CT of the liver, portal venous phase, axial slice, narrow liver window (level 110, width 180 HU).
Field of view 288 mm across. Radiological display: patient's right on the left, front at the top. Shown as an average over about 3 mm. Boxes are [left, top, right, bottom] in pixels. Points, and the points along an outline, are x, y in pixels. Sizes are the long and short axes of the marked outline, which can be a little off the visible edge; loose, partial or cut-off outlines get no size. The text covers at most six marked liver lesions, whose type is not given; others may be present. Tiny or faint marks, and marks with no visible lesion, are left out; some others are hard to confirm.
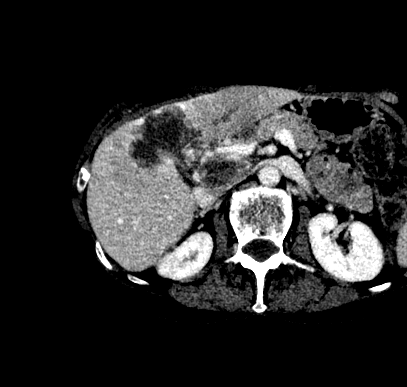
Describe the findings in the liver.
Two focal liver lesions are marked on this slice. (1) Hypoattenuating mass lesion, 5.2 x 3.6 cm, mainly in the right lobe, outline 169,107 177,107 181,110 186,124 200,133 198,142 194,146 189,143 178,158 169,157 153,168 144,168 138,165 130,152 131,144 136,138 135,131 147,116. (2) Hypoattenuating focal lesion, in the liver, at (249, 131).
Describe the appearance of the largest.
Lesion 1 measures about 50 HU against about 125 HU in the liver around it. It enhances only in part, measuring from about 30 to 90 HU.